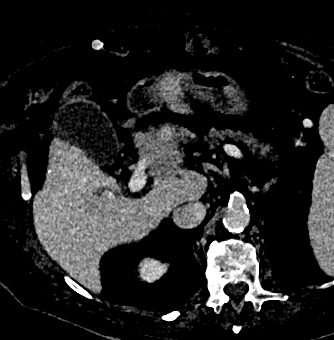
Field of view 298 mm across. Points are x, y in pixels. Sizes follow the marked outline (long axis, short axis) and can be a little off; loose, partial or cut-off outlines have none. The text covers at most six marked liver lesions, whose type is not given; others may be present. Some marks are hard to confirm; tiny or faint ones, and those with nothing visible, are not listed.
Portal venous liver CT, transverse slice, liver window, W 180 L 100.
Description: There is a hypoattenuating mass lesion in the liver. It is larger on the slices above. It measures about 85 HU against about 110 HU in the liver around it. Position: (158, 148).
IMPRESSION: Hypoattenuating mass lesion in the liver on this slice.